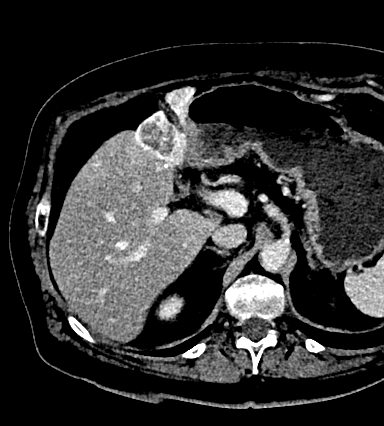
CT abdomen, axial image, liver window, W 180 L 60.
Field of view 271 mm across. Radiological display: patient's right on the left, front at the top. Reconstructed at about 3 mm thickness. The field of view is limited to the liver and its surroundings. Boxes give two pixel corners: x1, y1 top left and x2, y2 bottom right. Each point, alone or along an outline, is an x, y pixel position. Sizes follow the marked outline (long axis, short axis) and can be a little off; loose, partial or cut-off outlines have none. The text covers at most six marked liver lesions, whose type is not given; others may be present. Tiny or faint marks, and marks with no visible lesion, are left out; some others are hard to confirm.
{"findings": "This slice shows a hypoattenuating focal lesion in the liver, about 27 by 19 mm.", "appearance": "It is hypoattenuating to the liver parenchyma by about 25 HU (65 versus 90 HU). It is heterogeneous, ranging from about 35 to 100 HU.", "position": "Its bounding box is x1=141 y1=122 x2=173 y2=154.", "impression": "Hypoattenuating focal lesion in the liver, up to 2.7 cm here."}